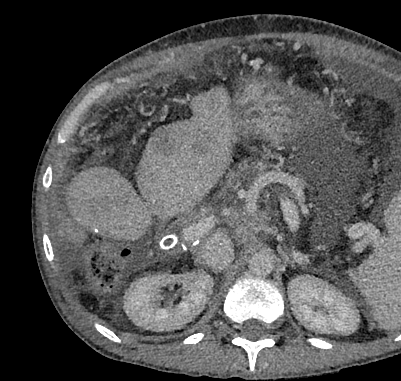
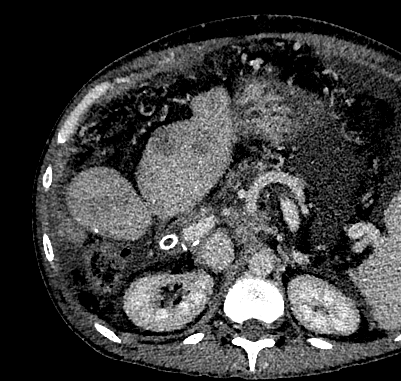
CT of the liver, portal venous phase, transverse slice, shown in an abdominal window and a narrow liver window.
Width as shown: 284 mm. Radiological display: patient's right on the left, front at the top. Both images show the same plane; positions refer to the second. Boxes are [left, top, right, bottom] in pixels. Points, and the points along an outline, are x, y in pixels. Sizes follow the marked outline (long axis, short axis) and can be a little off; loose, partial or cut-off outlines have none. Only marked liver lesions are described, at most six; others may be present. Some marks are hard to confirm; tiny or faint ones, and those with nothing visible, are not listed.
On this image: One marked liver lesion appears as two separate parts on this slice. (1a) 21 by 19 mm rounded hypoattenuating part in the liver, outline 162,129 171,130 180,139 178,146 168,154 163,154 156,151 152,145 152,141 156,133. (1b) Hypoattenuating part in the liver, at (202, 141). Part 1a measures about 50 HU against about 80 HU in the liver around it.